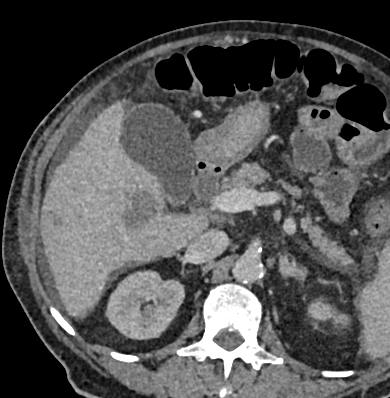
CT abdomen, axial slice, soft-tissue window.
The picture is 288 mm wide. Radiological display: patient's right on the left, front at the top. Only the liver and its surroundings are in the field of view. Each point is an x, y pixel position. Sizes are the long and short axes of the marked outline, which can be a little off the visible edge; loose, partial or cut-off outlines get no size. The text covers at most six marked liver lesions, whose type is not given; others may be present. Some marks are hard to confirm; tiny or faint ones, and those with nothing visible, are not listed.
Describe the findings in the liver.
Two marked liver lesions are seen on this slice. (1) 3.1 x 2.2 cm ovoid hypoattenuating lesion mostly in the right hepatic lobe, at (142, 207). (2) Hypoattenuating lesion, in the right hepatic lobe, at (55, 220). This slice passes near its upper end.
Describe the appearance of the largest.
Lesion 1 measures about 40 HU against about 85 HU in the liver around it.